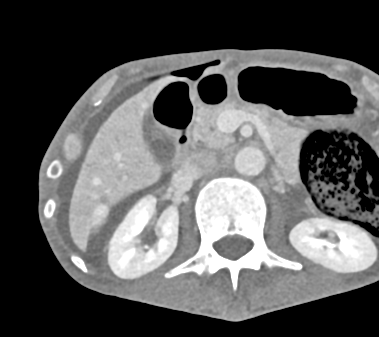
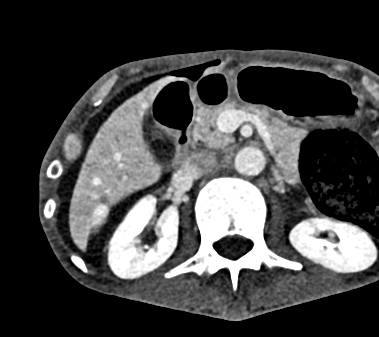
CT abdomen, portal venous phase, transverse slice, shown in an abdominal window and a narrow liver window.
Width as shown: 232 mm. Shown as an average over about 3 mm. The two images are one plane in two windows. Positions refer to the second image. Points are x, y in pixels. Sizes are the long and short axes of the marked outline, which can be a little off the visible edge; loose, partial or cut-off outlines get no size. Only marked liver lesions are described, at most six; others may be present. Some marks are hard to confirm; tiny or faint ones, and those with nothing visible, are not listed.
Findings: This slice shows a hyperattenuating lesion in the right hepatic lobe. This slice passes near its lower end. It measures about 160 HU against about 125 HU in the liver around it. Position: (101, 213).
Conclusion: Hyperattenuating lesion in the right hepatic lobe on this slice.